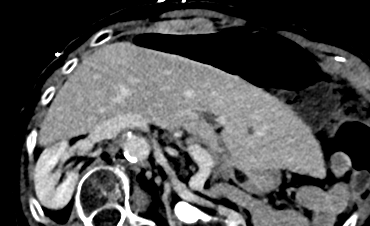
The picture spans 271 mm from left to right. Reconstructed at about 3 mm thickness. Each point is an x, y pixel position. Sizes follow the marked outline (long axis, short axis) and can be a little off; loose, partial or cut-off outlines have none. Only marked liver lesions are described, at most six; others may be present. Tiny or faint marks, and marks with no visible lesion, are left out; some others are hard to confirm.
CT of the liver with intravenous contrast, portal venous phase, axial image, narrow liver window (level 100, width 200 HU).
Description: There is a hypoattenuating lesion in the left lobe, measuring about 6 mm. It is too small to characterize. Position: (250, 130).
Summary: Hypoattenuating lesion, 6 mm, in the left lobe.